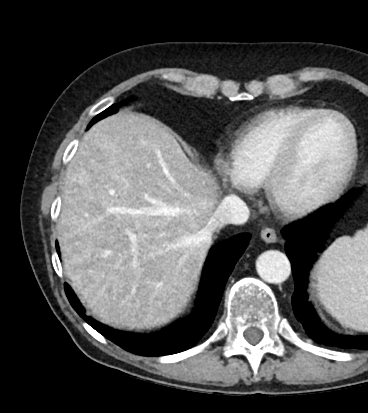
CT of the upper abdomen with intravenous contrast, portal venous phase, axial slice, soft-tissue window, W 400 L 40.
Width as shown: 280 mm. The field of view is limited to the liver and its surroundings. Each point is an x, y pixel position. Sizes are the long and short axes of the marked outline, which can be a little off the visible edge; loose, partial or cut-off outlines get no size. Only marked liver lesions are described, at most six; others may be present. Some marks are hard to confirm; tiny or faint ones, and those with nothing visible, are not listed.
Findings: There is an oval hypoattenuating lesion in the right lobe, measuring about 15 x 11 mm. It is hypoattenuating to the liver parenchyma by about 20 HU (105 versus 125 HU). Location on the image: (93, 209).
Summary: Oval hypoattenuating lesion, 1.5 cm, in the right lobe.